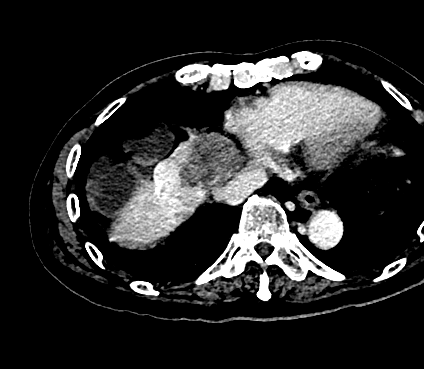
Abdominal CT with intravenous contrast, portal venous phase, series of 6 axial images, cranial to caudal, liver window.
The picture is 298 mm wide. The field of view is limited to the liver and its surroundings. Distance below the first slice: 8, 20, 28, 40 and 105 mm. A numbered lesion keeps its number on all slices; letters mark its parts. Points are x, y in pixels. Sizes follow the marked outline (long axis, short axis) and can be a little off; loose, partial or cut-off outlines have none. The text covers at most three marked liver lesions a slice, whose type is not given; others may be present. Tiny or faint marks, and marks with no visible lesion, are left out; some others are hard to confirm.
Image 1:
(1) There is a large lesion mostly in the right hepatic lobe, subcapsular. Position: (208, 161).
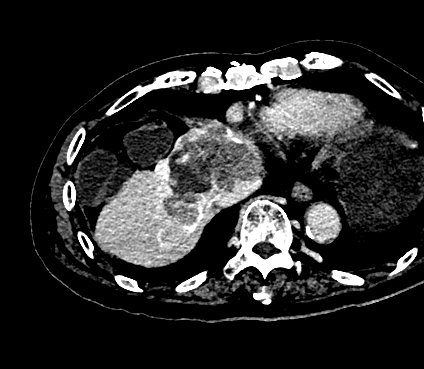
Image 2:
(1) Large lobulated hypoattenuating lesion mainly in the right lobe. It is hypoattenuating to the liver parenchyma by about 45 HU (65 versus 110 HU). It is partially enhancing, ranging from about 25 to 135 HU. Location on the image: (210, 157).
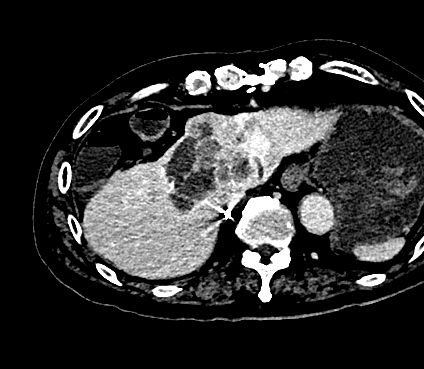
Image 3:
(1) This slice shows a large hypoattenuating mass in the liver. It is hypoattenuating to the liver parenchyma by about 50 HU (65 versus 115 HU). It enhances only in part, measuring from about 25 to 140 HU. Position: (203, 160).
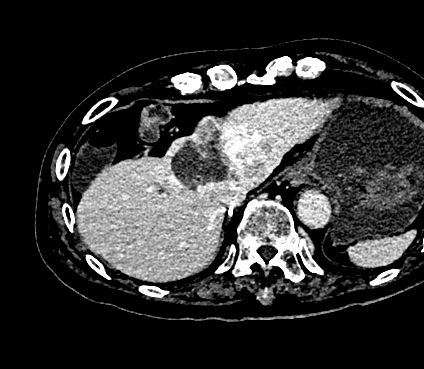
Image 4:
(1) A large lesion with heterogeneous contrast enhancement is seen in the liver. It lies at (223, 156).
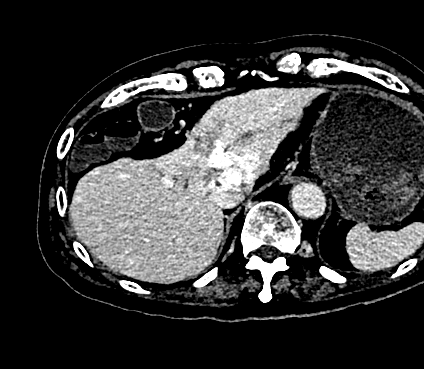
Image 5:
(1) An ovoid heterogeneous mass lesion is seen in the liver; it measures about 42 x 32 mm on this slice. It contains markedly hyperattenuating material (over 300 HU).
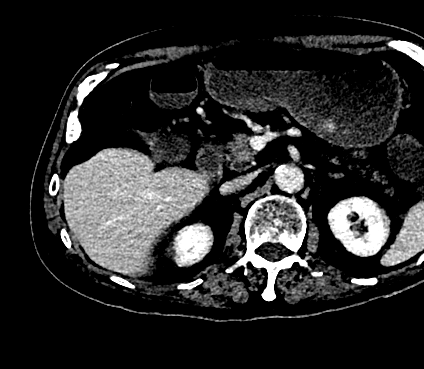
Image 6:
No marked lesion here. Liver attenuation is about 105 HU.
Summary: One marked liver lesion is seen on these slices.